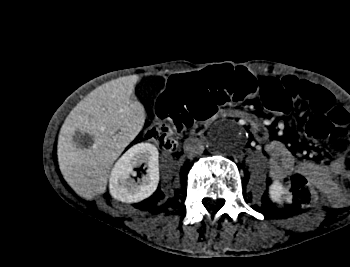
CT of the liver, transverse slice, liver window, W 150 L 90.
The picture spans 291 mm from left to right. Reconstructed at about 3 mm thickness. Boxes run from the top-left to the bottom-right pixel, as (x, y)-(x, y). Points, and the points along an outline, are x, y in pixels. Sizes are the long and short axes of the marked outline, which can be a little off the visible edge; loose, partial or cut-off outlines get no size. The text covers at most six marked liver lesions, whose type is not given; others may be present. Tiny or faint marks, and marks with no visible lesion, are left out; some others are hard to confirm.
On this image: There is a hypoattenuating lesion in the right lobe, measuring about 1.8 x 1.5 cm. It is hypoattenuating to the liver parenchyma by about 45 HU (60 versus 105 HU). Its edge follows (76, 131) (88, 133) (93, 137) (93, 143) (89, 148) (80, 148) (76, 146) (73, 141) (73, 135).
Conclusion: Hypoattenuating lesion in the right lobe, up to 1.8 cm here.